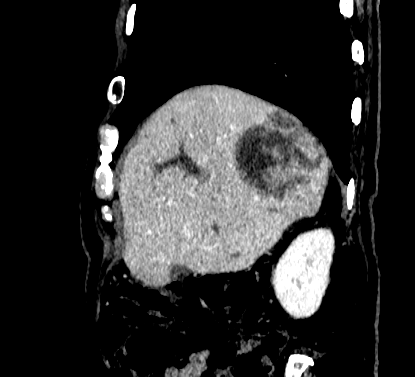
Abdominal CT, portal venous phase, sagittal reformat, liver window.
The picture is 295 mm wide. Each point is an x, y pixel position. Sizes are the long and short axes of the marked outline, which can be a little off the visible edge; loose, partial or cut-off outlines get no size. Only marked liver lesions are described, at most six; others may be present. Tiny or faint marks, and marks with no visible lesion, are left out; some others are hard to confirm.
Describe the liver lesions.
There is a hypoattenuating lesion in the right hepatic lobe, measuring about 6.2 x 5.9 cm.
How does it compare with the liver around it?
It is hypoattenuating to the liver parenchyma by about 50 HU (55 versus 105 HU). It enhances only in part, measuring from about 25 to 90 HU.